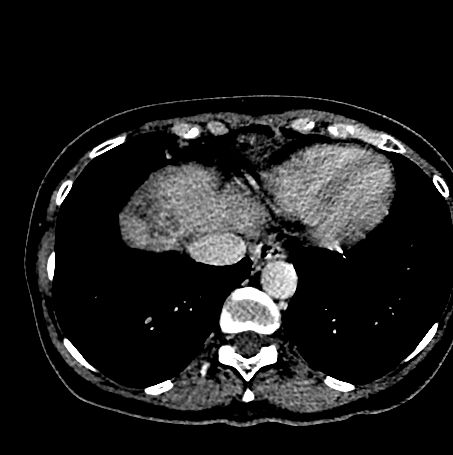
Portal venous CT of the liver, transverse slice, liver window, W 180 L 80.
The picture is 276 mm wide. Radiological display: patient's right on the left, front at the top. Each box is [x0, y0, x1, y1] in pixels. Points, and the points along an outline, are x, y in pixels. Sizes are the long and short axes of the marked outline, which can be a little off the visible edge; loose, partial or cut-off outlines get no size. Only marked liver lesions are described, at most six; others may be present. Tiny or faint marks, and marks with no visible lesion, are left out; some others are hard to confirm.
Findings: A hypoattenuating mass lesion is seen mainly in the right lobe. This slice passes near its upper end. It is hypoattenuating to the liver parenchyma by about 25 HU (55 versus 80 HU). It is partially enhancing, ranging from about 30 to 90 HU. Location on the image: (160, 223).
Summary: Hypoattenuating mass lesion mainly in the right lobe.